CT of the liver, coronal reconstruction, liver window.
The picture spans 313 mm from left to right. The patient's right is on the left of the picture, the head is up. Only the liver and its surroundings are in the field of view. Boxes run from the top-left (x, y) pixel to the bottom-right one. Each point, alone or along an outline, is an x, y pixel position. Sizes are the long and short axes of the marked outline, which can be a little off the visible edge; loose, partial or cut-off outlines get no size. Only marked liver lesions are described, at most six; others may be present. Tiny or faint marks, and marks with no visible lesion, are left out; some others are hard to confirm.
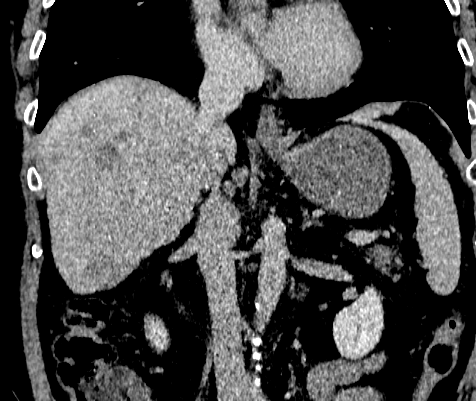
Findings: There are at least four marked areas on this plane; they are parts of at least three liver lesions. (1) Slightly hypoattenuating focal lesion in the right lobe, subcapsular, at (102, 270). (2a) 21 by 19 mm round hypoattenuating part in the right liver lobe, within (94, 143) to (122, 171). (3) Hypoattenuating focal lesion, 10 by 8 mm, in the right lobe, within (80, 125) to (93, 136). (2b) Hypoattenuating part, 9 by 6 mm, in the right hepatic lobe, within (116, 131) to (128, 140). Lesion 1 measures about 65 HU against about 80 HU in the liver around it.
IMPRESSION: Multiple liver lesions in the right lobe. All are hypoattenuating to the liver.